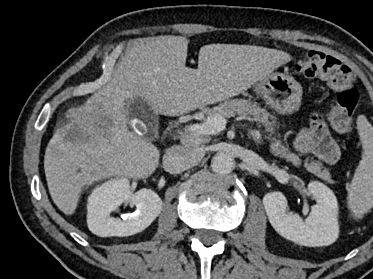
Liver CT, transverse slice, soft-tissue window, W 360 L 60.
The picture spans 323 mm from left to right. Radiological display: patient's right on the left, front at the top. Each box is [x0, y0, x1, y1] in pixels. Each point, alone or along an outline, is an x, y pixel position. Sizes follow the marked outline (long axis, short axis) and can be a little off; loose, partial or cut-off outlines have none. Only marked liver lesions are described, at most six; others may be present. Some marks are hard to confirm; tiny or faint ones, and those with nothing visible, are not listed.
{"findings": "Two focal liver lesions are marked on this slice. (1) 5.0 x 3.6 cm hypoattenuating lesion in the right hepatic lobe, within [61, 104, 117, 149]. (2) 0.4 cm hypoattenuating lesion in the right liver lobe, within [77, 169, 80, 172]. Lesion 2 is too small to characterize.", "appearance": "Lesion 1's attenuation is about 60 HU; the adjacent liver is about 85 HU.", "impression": "Two liver lesions in the right lobe, the largest 5.0 cm on this slice."}